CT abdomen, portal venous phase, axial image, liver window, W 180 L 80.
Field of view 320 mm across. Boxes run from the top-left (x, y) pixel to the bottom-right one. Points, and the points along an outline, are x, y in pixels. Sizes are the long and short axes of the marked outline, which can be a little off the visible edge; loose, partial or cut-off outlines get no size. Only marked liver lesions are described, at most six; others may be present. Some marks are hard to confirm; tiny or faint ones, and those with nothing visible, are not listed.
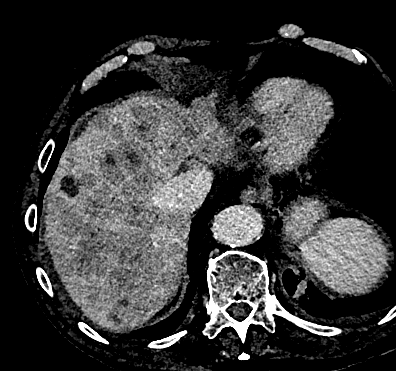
{"findings": "This slice shows at least six marked areas, which belong to at least two liver lesions. (1a) Large hypoattenuating part, mostly in the right hepatic lobe, at (133, 266). (1b) Slightly hypoattenuating part, in the liver, at (147, 118). (1c) Hypoattenuating part, in the liver, at (186, 131). (1d) Round hypoattenuating part, 18 by 16 mm, in the right liver lobe, outline 66,176 73,177 80,183 78,193 74,196 68,196 61,189 60,186 61,180. (1e) Hypoattenuating part, in the right liver lobe, anteriorly, at (100, 120). (2) 12 by 9 mm slightly hypoattenuating lesion in the right hepatic lobe, outline 113,125 118,125 121,127 123,131 121,137 116,137 113,134 111,128.", "appearance": "Part 1a measures about 70 HU against about 90 HU in the liver around it. It may consist of adjoining lesions.", "impression": "Multiple liver lesions. All are hypoattenuating to the liver."}